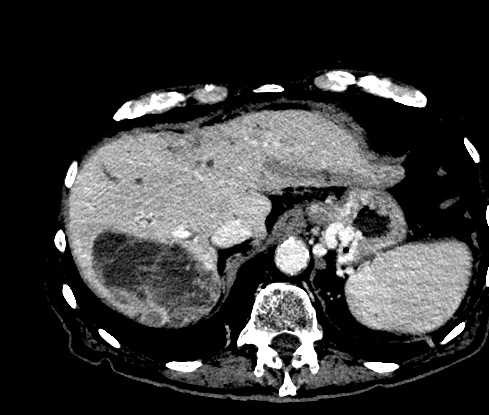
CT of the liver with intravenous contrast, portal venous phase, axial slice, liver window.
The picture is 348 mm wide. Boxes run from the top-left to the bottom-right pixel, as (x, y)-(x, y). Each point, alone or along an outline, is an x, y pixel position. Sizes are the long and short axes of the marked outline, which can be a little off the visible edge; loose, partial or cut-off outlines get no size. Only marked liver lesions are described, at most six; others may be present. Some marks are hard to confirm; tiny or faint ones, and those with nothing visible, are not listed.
Description: This slice shows three marked liver lesions. (1) 96 by 61 mm hypoattenuating mass in the right hepatic lobe, within (92, 231)-(220, 326). (2) 8 by 6 mm hypoattenuating focal lesion in the left liver lobe, within (323, 171)-(331, 181). (3) Hypoattenuating lesion in the liver, at (170, 148). At this size, lesion 2 is too small to characterize. Lesion 1 measures about 45 HU against about 105 HU in the liver around it. It enhances only in part, measuring from about 25 to 80 HU.
Conclusion: Three liver lesions in both lobes, the largest 9.6 cm on this slice. All are hypoattenuating to the liver.